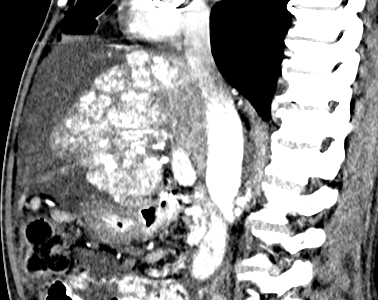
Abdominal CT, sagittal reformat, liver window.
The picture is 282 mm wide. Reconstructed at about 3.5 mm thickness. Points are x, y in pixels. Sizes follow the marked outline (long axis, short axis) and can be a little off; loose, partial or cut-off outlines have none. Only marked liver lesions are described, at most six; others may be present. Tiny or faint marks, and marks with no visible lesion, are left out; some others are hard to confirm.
Findings: Large hyperattenuating mass in the left lobe. Its attenuation is about 85 HU; the adjacent liver is about 30 HU. It is heterogeneous. It lies at (110, 138).
Impression: Large hyperattenuating mass in the left lobe on this plane.